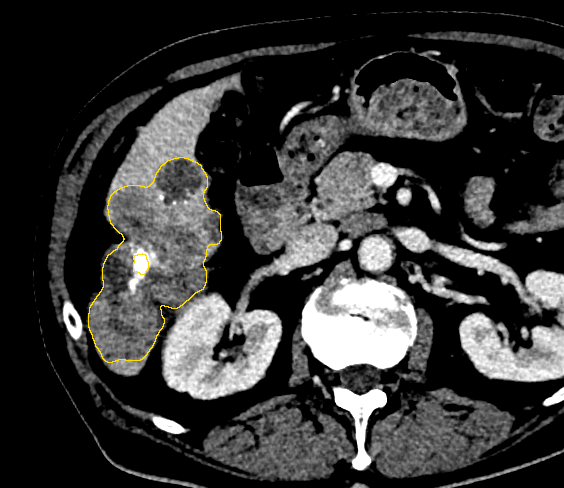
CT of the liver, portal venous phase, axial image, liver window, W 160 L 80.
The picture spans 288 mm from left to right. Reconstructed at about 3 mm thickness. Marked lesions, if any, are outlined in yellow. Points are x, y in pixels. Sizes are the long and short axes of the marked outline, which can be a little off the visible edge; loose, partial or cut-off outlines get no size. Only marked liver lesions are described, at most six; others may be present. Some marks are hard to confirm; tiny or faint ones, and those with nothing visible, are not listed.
On this image: There is a lobulated hypoattenuating mass lesion in the right hepatic lobe, abutting the liver capsule, measuring about 111 by 60 mm overall. Its attenuation is about 70 HU; the adjacent liver is about 110 HU. It is partially enhancing, ranging from about 35 to 105 HU. Its outline is notched, as when neighboring lesions touch.
IMPRESSION: Lobulated hypoattenuating mass lesion in the right hepatic lobe, up to 11.1 cm here.